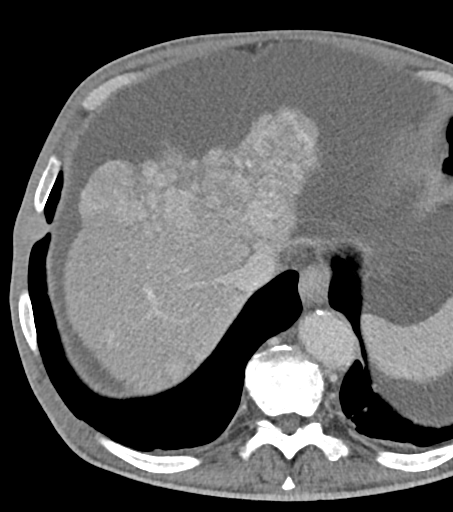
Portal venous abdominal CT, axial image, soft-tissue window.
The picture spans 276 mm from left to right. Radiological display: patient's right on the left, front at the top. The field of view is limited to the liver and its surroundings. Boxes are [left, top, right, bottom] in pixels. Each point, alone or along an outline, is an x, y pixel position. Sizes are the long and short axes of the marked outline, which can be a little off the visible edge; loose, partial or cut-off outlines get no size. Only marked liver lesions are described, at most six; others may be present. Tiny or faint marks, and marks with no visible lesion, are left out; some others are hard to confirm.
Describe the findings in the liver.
This slice shows a large mass with heterogeneous enhancement in the liver.
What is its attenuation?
It ranges from about 55 to 115 HU. It may consist of adjoining lesions.
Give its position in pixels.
Position: (253, 191).